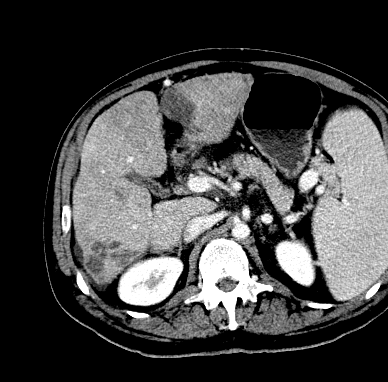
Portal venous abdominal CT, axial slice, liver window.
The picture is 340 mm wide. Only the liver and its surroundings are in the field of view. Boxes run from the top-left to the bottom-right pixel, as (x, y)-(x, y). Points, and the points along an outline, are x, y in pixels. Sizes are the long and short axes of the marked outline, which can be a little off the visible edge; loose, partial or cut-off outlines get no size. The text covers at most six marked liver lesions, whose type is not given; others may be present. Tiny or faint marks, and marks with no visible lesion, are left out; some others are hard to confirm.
FINDINGS: One marked liver lesion appears as at least two separate parts on this slice. (1a) Hypoattenuating, poorly enhancing part in the right hepatic lobe, toward the back, at (101, 252). It is larger on the slices above. (1b) Oval hypoattenuating part, mainly in the left lobe, subcapsular, at (179, 107). It is larger on the slices above. Part 1a is hypoattenuating to the liver parenchyma by about 40 HU (45 versus 85 HU). It may consist of adjoining lesions.